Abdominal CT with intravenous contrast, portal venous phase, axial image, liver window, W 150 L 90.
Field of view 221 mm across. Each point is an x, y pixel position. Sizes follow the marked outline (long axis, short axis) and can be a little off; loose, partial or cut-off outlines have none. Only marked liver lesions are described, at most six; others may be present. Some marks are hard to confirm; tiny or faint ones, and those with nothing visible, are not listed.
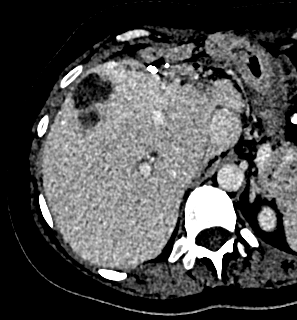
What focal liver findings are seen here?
A hypoattenuating lesion is seen in the right liver lobe, anteriorly; it measures about 41 by 28 mm on this slice.
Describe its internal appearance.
It is hypoattenuating to the liver parenchyma by about 75 HU (35 versus 110 HU). It enhances only in part, measuring from about 15 to 75 HU. It is well defined.